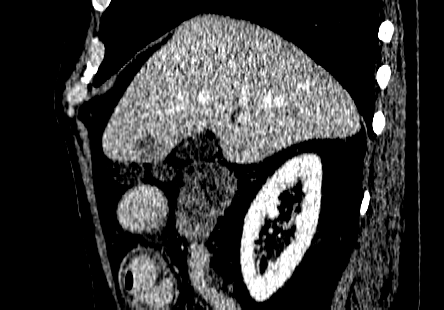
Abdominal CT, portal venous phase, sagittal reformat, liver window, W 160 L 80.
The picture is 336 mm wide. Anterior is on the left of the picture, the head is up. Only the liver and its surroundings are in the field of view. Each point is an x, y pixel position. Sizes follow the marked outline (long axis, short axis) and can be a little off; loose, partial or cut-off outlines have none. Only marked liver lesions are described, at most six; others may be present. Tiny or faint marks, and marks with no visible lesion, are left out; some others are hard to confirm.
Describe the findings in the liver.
This plane shows a hypoattenuating focal lesion in the liver.
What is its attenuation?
Its attenuation is about 60 HU; the adjacent liver is about 95 HU.
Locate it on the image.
It lies at (148, 147).